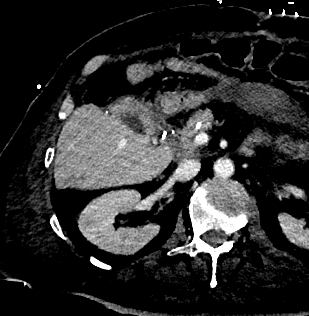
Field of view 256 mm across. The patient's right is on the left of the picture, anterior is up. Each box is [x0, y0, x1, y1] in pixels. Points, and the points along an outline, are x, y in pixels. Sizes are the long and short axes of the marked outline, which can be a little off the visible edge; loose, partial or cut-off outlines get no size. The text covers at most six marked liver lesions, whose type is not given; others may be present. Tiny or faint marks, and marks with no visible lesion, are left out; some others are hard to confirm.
CT of the liver with intravenous contrast, portal venous phase, transverse slice, liver window.
Description: No liver lesion is outlined on this slice.